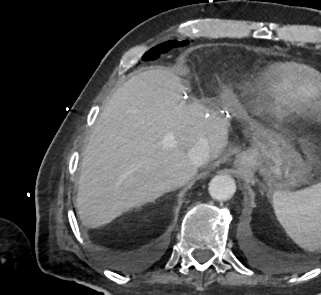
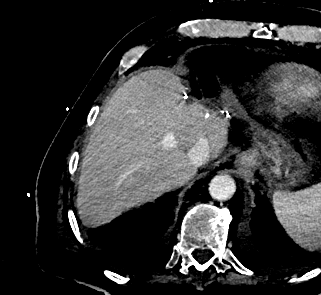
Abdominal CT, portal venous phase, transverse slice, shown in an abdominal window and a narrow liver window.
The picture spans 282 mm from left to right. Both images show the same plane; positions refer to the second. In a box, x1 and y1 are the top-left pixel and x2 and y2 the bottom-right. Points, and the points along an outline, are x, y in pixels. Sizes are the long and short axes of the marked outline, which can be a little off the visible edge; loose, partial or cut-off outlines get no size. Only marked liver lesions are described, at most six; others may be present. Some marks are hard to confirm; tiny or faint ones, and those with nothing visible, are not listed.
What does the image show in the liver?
No focal liver lesion is marked on this slice.